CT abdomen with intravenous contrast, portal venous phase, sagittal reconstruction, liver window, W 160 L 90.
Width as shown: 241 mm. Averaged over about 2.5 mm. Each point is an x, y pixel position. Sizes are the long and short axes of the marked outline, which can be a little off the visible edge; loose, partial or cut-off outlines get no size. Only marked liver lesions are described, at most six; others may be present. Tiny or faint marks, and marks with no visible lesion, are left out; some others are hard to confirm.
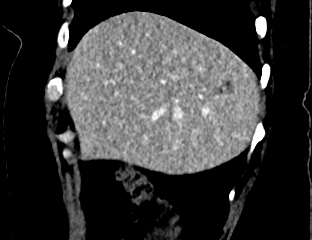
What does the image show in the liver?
Rounded hypoattenuating focal lesion in the right lobe, toward the back, about 1.4 x 1.1 cm.
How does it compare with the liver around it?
It is hypoattenuating to the liver parenchyma by about 30 HU (75 versus 105 HU).
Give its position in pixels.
Location on the image: (226, 87).